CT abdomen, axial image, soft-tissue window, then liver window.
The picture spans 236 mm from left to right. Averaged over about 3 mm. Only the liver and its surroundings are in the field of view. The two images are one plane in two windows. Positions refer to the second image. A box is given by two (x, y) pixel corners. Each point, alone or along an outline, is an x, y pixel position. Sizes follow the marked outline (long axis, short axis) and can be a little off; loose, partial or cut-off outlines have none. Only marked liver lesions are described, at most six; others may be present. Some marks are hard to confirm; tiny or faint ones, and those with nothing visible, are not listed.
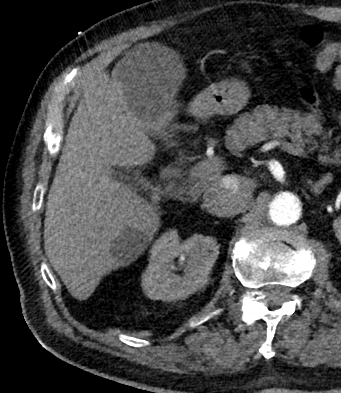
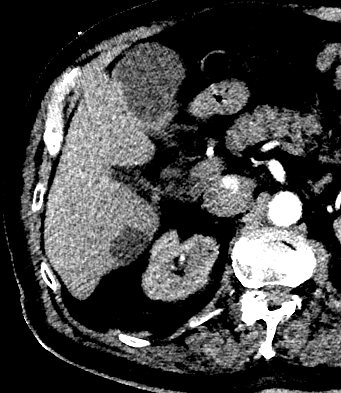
Oval hypoattenuating focal lesion in the right hepatic lobe. It is larger on the slices below. Its attenuation is about 10 HU; the adjacent liver is about 50 HU. Position: (129, 244).